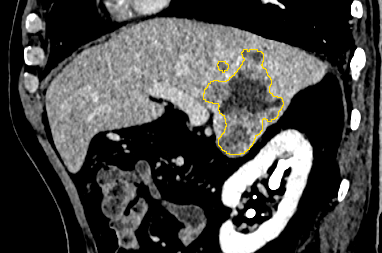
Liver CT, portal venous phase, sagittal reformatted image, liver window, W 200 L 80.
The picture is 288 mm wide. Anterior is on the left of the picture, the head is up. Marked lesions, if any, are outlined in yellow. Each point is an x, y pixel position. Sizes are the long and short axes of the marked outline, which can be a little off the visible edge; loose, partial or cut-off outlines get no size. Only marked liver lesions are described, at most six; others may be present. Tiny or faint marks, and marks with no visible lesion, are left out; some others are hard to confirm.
- Findings: This plane shows two marked areas that join into one lesion outside it. (1a) Hypoattenuating part in the right liver lobe, 8.0 x 5.8 cm overall, at (245, 100). (1b) 0.8 x 0.6 cm hypoattenuating part in the right lobe, at (222, 66).
- Appearance: Part 1a measures about 60 HU against about 110 HU in the liver around it. It is partially enhancing, ranging from about 15 to 105 HU. It may consist of adjoining lesions.